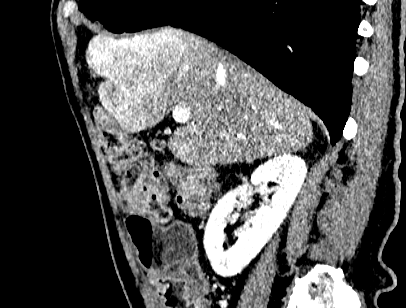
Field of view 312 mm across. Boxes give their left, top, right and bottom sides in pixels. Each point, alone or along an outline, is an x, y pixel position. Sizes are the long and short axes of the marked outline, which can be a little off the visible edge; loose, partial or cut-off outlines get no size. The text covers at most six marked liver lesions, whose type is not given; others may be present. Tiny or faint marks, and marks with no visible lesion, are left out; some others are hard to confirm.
CT of the liver with intravenous contrast, portal venous phase, sagittal reformatted image, narrow liver window (level 50, width 180 HU).
FINDINGS: This plane shows a lesion in the left liver lobe, about 12 x 11 mm. It lies within left=107, top=86, right=119, bottom=99.
Impression: Lesion, 1.2 cm, in the left liver lobe.